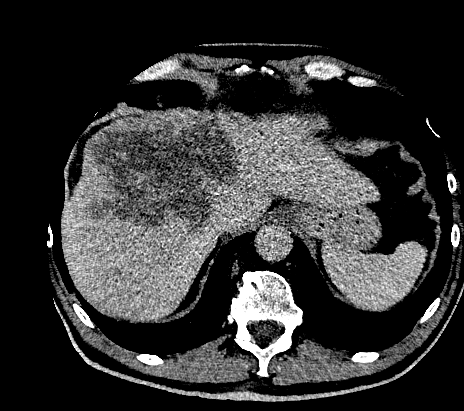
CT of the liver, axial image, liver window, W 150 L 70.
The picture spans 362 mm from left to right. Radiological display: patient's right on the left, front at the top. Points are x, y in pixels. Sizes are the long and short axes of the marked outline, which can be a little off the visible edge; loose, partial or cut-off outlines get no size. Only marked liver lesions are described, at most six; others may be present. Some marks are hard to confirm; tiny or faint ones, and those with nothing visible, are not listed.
- Findings: One marked liver lesion appears as two separate parts on this slice. (1a) Large hypoattenuating part, mostly in the right hepatic lobe, at (143, 169). (1b) Hypoattenuating part in the left liver lobe, at (236, 120).
- Appearance: Part 1a's attenuation is about 45 HU; the adjacent liver is about 80 HU.